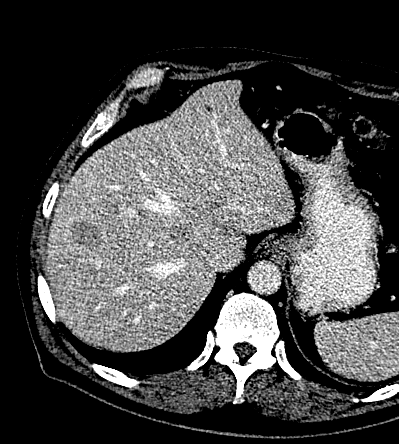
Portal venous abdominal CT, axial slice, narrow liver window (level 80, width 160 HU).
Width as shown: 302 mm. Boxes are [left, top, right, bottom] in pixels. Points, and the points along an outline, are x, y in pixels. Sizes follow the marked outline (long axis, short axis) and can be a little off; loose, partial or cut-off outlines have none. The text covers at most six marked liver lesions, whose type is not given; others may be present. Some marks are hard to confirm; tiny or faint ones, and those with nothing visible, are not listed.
Description: Three focal liver lesions are marked on this slice. (1) Hypoattenuating focal lesion, in the right hepatic lobe, at (83, 233). This slice passes near its upper end. (2) Hypoattenuating lesion, in the liver, at (182, 231). It is larger on the slices above. (3) 3 mm hypoattenuating lesion in the left liver lobe, within [207, 107, 210, 109]. Lesion 3 is too small to characterize. Lesion 1 is hypoattenuating to the liver parenchyma by about 20 HU (80 versus 100 HU).
Conclusion: Three liver lesions in both lobes on this slice. All are hypoattenuating to the liver.